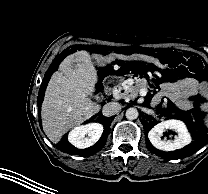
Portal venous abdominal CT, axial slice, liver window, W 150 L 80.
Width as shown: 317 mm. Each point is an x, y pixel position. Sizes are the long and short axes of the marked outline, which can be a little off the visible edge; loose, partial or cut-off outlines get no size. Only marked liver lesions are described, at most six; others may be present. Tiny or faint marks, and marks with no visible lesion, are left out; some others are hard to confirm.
{"findings": "There is a hypoattenuating focal lesion in the liver.", "appearance": "Its attenuation is about 75 HU; the adjacent liver is about 95 HU.", "position": "(74, 65).", "impression": "Hypoattenuating focal lesion in the liver."}